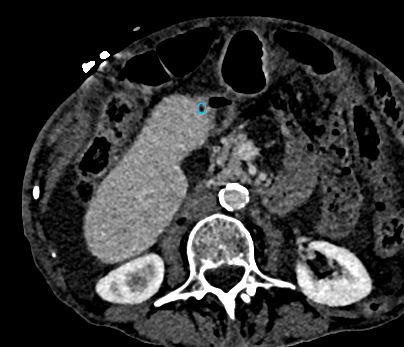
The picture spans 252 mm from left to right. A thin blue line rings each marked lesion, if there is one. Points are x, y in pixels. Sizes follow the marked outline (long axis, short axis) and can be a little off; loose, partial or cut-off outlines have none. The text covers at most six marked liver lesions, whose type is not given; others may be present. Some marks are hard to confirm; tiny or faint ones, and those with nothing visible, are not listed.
CT abdomen with intravenous contrast, portal venous phase, axial image, liver window.
On this image: This slice shows a hypoattenuating lesion in the left hepatic lobe, about 0.5 cm. It is too small to characterize.
Impression: Hypoattenuating lesion in the left hepatic lobe, 5 mm on this slice.